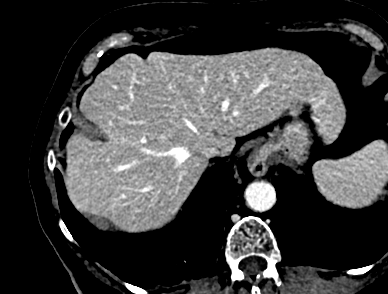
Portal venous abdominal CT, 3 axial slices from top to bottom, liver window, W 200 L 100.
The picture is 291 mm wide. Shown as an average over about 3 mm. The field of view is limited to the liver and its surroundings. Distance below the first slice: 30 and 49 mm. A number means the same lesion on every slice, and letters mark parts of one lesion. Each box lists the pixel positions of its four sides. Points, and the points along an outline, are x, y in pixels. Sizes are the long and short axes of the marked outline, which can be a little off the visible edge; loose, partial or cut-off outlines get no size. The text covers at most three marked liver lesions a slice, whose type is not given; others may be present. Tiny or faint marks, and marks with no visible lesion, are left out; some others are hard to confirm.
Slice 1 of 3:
No marked lesion here. Liver attenuation is about 120 HU.
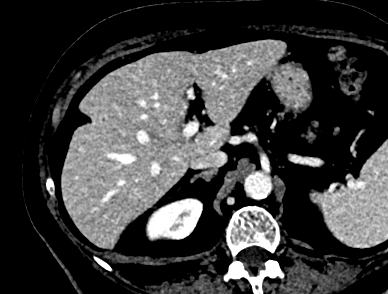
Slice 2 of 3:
No liver lesion is outlined on this slice. Liver attenuation is about 120 HU.
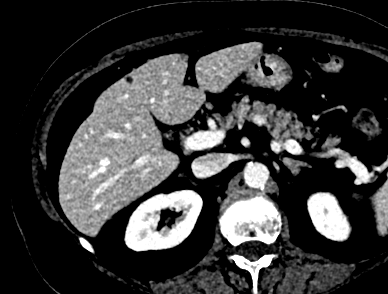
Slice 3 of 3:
(1) This slice shows a hypoattenuating lesion in the right liver lobe, anteriorly, abutting the liver capsule, about 0.6 cm. At this size it is too small to characterize. Position: left=126, top=76, right=132, bottom=83.
IMPRESSION: These slices show one marked liver lesion in the right lobe.